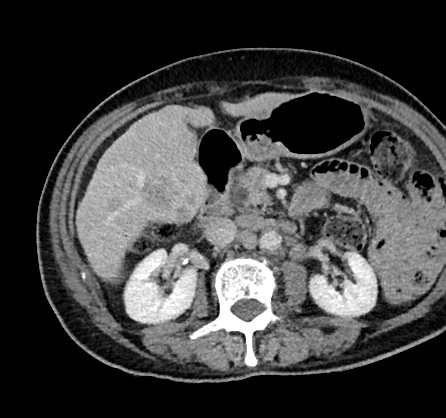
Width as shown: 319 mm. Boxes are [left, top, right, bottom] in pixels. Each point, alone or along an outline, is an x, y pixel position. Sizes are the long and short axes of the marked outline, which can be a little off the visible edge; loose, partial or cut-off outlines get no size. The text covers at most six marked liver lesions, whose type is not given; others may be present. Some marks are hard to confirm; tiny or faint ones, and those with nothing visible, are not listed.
CT abdomen with intravenous contrast, portal venous phase, transverse slice, soft-tissue window.
Findings: At least three marked liver lesions are seen on this slice. (1) Hypoattenuating lesion, 2.6 x 2.3 cm, mostly in the right hepatic lobe, outline 162,177 172,182 177,194 169,208 156,209 146,201 143,193 143,187 146,181 156,180. (2) 1.1 x 0.9 cm hypoattenuating focal lesion in the right hepatic lobe, outline 112,198 117,198 121,202 121,205 115,210 110,210 107,206 108,201. (3) Rounded hypoattenuating lesion, 1.0 x 0.9 cm, in the right hepatic lobe, outline 179,207 185,207 187,209 187,217 182,218 177,215 176,211. Lesion 1 is hypoattenuating to the liver parenchyma by about 25 HU (85 versus 110 HU).
Impression: Multiple liver lesions in the right lobe, up to 2.6 cm here. All are hypoattenuating to the liver.